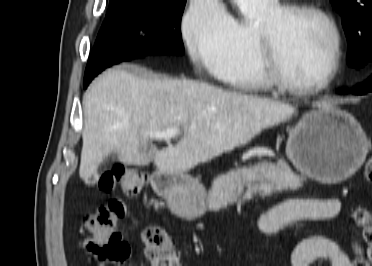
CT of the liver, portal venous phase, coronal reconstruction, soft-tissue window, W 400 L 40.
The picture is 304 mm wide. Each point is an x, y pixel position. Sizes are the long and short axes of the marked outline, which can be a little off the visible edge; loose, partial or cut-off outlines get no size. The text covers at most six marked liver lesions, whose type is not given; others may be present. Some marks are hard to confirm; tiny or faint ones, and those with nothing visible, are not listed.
Findings: This plane shows a hypoattenuating lesion in the right lobe. Position: (146, 150).
Summary: Hypoattenuating lesion in the right lobe on this plane.